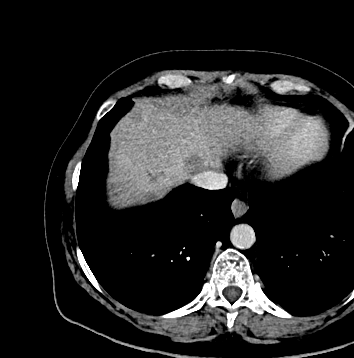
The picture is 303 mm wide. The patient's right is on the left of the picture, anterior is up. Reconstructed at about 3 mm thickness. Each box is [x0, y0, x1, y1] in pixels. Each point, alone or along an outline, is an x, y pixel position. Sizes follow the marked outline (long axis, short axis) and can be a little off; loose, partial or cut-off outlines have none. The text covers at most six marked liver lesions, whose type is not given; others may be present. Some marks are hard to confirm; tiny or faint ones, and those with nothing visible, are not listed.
CT of the upper abdomen with intravenous contrast, portal venous phase, axial slice, liver window, W 200 L 60.
At least three marked liver lesions are seen on this slice. (1) Hypoattenuating lesion, 19 x 18 mm, in the liver, outline 194,154 199,156 202,159 203,168 200,172 190,175 184,170 183,167 184,160 188,156. (2) Hypoattenuating focal lesion, 9 x 7 mm, in the right lobe, abutting the liver capsule, outline 148,193 154,194 155,198 153,200 147,200 145,196. (3) Hypoattenuating lesion, in the liver, at (153, 178). Lesion 1 measures about 55 HU against about 85 HU in the liver around it.